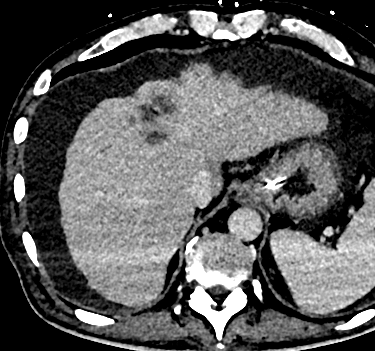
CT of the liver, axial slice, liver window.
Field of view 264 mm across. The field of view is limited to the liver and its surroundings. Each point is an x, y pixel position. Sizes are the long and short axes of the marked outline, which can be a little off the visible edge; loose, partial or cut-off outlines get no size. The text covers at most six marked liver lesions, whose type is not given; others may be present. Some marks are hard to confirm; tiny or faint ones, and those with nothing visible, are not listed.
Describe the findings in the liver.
Lobulated hypoattenuating mass in the liver.
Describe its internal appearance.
It measures about 60 HU against about 95 HU in the liver around it. It is heterogeneous, ranging from about 35 to 85 HU. It could be a cluster of lesions or two adjacent lesions that have merged.
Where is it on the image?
Position: (149, 115).